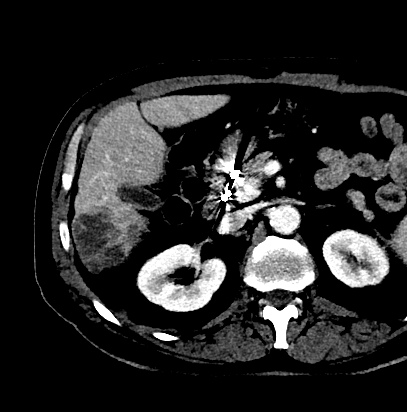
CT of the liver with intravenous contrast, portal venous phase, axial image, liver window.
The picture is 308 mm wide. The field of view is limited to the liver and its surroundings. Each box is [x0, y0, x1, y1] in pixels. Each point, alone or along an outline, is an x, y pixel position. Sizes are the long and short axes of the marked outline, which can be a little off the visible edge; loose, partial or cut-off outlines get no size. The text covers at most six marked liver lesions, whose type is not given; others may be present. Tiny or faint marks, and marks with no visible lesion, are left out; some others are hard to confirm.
Findings: There is a poorly enhancing, hypoattenuating lesion in the right liver lobe, subcapsular, measuring about 50 by 45 mm. It measures about 40 HU against about 85 HU in the liver around it. Its bounding box is [73, 212, 138, 271].
IMPRESSION: Poorly enhancing, hypoattenuating lesion, 5.0 cm, in the right liver lobe.